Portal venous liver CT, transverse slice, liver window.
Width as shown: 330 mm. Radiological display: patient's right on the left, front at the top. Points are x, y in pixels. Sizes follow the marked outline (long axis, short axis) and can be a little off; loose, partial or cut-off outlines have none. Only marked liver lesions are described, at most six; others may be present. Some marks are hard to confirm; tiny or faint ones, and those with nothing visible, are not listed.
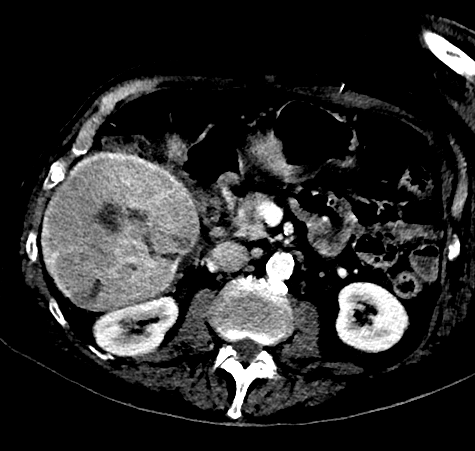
Description: This slice shows a round mass mainly in the right lobe, about 109 by 103 mm. It shows heterogeneous contrast enhancement, from about 50 to 110 HU.
IMPRESSION: Round mass, 10.9 cm, mainly in the right lobe.